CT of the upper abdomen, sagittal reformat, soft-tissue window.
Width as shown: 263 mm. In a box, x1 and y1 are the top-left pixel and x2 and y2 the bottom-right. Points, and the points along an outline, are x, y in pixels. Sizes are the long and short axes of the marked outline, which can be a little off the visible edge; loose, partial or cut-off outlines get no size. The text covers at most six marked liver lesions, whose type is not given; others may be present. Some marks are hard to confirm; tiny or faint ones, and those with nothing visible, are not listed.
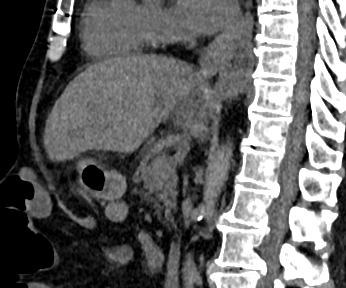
Description: Two marked liver lesions are seen on this plane. (1) Lesion, in the liver, at (184, 107). (2) Focal lesion, 10 by 9 mm, in the left liver lobe, outline 157,92 162,92 165,95 165,100 161,104 157,104 154,102 154,96.
Summary: Multiple liver lesions.